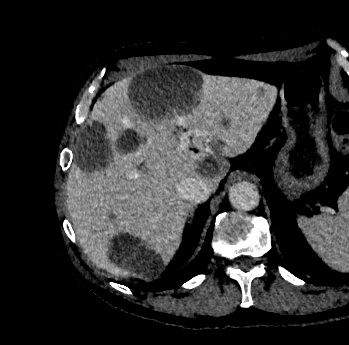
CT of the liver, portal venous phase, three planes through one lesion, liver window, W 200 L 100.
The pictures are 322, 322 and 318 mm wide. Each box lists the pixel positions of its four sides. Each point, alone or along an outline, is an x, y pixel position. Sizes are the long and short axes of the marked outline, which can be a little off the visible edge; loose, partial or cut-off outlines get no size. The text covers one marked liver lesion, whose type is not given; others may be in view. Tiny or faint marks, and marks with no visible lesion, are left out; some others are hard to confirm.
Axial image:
A hypoattenuating lesion is seen in the right lobe, posteriorly, abutting the liver capsule; it measures about 56 x 32 mm on this slice. Its attenuation is about 40 HU; the adjacent liver is about 105 HU. It is well circumscribed. It lies within left=108, top=233, right=163, bottom=278.
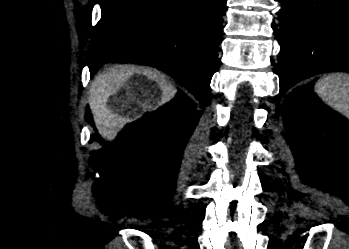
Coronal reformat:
52 x 36 mm. Its bounding box is left=107, top=73, right=161, bottom=118.
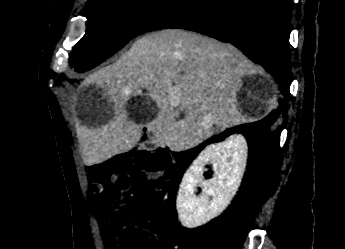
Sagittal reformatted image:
44 x 35 mm. Position: left=236, top=74, right=276, bottom=118.
IMPRESSION: The lesion spans 53 mm transverse, 42 mm anteroposterior and 43 mm craniocaudal, volume about 39 mL.